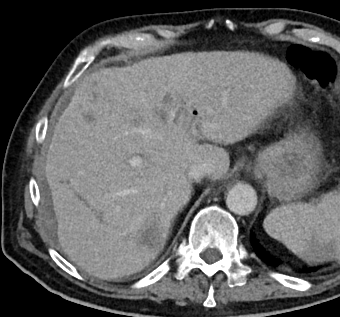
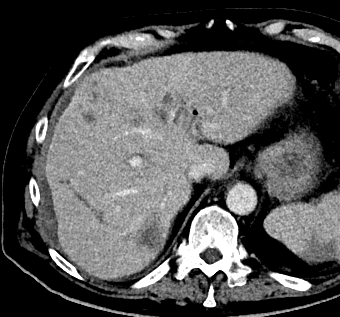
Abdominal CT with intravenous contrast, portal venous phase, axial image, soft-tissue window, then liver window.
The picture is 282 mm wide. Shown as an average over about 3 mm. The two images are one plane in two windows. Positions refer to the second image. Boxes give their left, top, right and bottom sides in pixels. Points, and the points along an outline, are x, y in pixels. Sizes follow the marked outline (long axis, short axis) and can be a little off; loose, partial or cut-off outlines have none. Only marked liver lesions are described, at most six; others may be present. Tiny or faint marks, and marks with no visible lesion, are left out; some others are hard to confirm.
This slice shows six marked areas, which belong to two liver lesions. (1) Hypoattenuating, poorly enhancing lesion, 29 x 22 mm, in the right liver lobe, posteriorly, within left=136, top=216, right=162, bottom=250. (2a) Hypoattenuating part, in the liver, at (137, 119). This slice passes near its upper end. (2b) Poorly enhancing, hypoattenuating part in the right lobe, at (88, 116). This slice passes near its upper end. (2c) Poorly enhancing, hypoattenuating part, in the liver, at (162, 115). This slice passes near its upper end. (2d) Poorly enhancing, hypoattenuating part in the liver, at (168, 99). It is larger on the slices below. (2e) Hypoattenuating, poorly enhancing part in the right hepatic lobe, anteriorly, at (95, 94). It is larger on the slices below. Lesion 1 measures about 55 HU against about 95 HU in the liver around it.